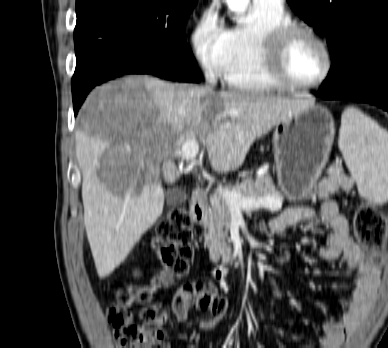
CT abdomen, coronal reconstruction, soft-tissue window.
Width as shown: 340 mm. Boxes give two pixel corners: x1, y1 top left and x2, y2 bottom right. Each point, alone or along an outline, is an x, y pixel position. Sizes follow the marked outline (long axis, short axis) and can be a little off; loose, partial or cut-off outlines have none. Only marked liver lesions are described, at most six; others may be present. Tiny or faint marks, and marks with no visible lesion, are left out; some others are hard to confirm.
On this image: One marked liver lesion appears as two separate parts on this plane. (1a) Large hypoattenuating part, mainly in the right lobe, at (138, 137). (1b) Hypoattenuating part, 3.6 x 2.3 cm, in the liver, within x1=198 y1=94 x2=223 y2=130. Part 1a is hypoattenuating to the liver parenchyma by about 60 HU (65 versus 125 HU). Its outline is notched, as when neighboring lesions touch.